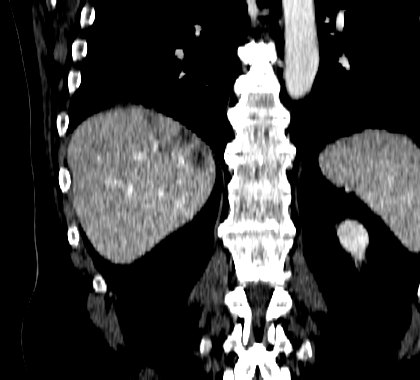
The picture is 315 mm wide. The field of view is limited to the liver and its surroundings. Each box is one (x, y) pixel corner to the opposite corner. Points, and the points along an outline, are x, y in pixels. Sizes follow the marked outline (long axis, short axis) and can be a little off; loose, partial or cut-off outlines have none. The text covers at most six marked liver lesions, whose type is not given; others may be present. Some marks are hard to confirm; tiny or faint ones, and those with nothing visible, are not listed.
CT of the liver, portal venous phase, coronal reformatted image, liver window, W 200 L 100.
Three focal liver lesions are marked on this plane. (1) 17 x 15 mm round hypoattenuating, poorly enhancing focal lesion in the right hepatic lobe, within (191, 148) to (208, 167). (2) Poorly enhancing, hypoattenuating focal lesion, 15 x 13 mm, in the right hepatic lobe, subcapsular, within (176, 128) to (193, 147). (3) 12 x 8 mm hypoattenuating lesion in the right liver lobe, within (146, 112) to (156, 127). Lesion 1 is hypoattenuating to the liver parenchyma by about 65 HU (50 versus 115 HU).